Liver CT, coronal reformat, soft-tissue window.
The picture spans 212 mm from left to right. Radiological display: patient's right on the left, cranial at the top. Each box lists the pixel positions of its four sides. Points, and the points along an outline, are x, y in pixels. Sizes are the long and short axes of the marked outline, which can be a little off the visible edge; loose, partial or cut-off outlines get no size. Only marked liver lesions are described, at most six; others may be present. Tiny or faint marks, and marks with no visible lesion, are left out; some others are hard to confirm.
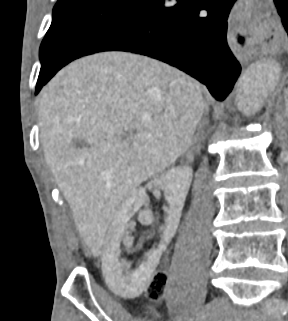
A hypoattenuating focal lesion is seen in the right hepatic lobe; it measures about 1.4 x 0.7 cm on this plane. Its attenuation is about 45 HU; the adjacent liver is about 105 HU. It is well circumscribed. Location on the image: left=71, top=138, right=89, bottom=147.